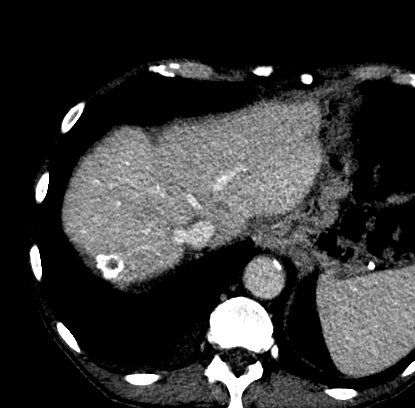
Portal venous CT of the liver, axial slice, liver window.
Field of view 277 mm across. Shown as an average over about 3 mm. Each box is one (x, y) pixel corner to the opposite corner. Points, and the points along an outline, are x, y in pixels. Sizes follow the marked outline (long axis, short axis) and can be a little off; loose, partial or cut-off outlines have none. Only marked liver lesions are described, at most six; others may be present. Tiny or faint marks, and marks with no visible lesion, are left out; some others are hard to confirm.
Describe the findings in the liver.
There is a hyperattenuating focal lesion in the right lobe, posteriorly, subcapsular.
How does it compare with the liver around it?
It is hyperattenuating to the liver parenchyma by about 75 HU (195 versus 120 HU). It contains markedly hyperattenuating material (over 300 HU) at (107, 273).
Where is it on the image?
Location on the image: (107, 268).